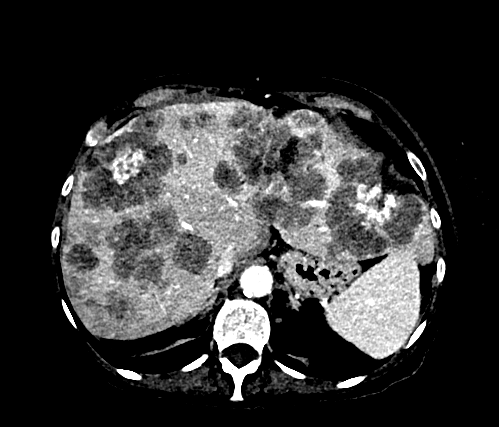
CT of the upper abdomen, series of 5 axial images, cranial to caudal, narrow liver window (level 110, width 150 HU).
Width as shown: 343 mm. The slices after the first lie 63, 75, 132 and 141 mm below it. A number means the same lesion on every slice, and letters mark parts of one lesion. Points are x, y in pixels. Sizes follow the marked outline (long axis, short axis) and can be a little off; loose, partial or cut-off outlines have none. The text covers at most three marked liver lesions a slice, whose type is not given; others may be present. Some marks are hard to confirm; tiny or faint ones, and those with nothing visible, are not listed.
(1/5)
This slice shows seven marked areas, which belong to three liver lesions. (1a) Large hypoattenuating part mostly in the left hepatic lobe, at (271, 159). (1b) Hypoattenuating part mainly in the right lobe, 118 x 73 mm overall, at (127, 171). (2) 23 x 19 mm rounded hypoattenuating focal lesion in the right hepatic lobe, at (80, 256). Part 1a measures about 95 HU against about 135 HU in the liver around it. It is heterogeneous, ranging from about 50 to 155 HU.
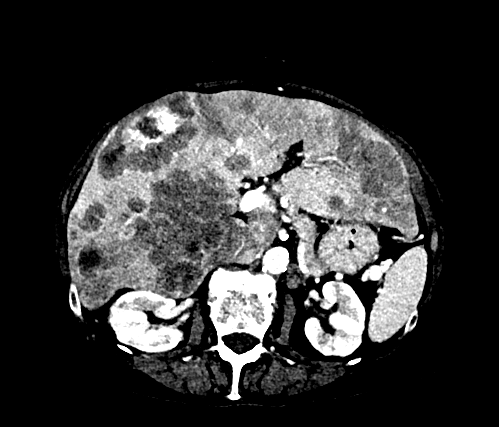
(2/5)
This slice shows nine marked areas, which belong to three liver lesions. (1a) Hypoattenuating part, 91 x 84 mm, in the liver, at (188, 225). (1b) Heterogeneous part, 80 x 42 mm, in the liver, at (148, 141). (1c) Large hypoattenuating part, in the left lobe, at (378, 173). Part 1a is hypoattenuating to the liver parenchyma by about 50 HU (85 versus 135 HU). It is heterogeneous, ranging from about 60 to 120 HU.
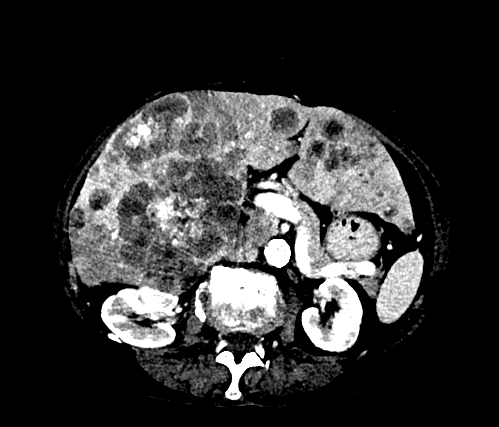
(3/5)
There are at least six marked areas on this slice; they are parts of at least two liver lesions. (1a) Hypoattenuating part in the liver, 139 x 93 mm overall, at (170, 230). (1b) Hypoattenuating part, in the left liver lobe, at (334, 156). (1c) Round hypoattenuating part, 20 x 18 mm, in the left lobe, at (284, 119). Part 1a is hypoattenuating to the liver parenchyma by about 35 HU (95 versus 130 HU). Its attenuation is heterogeneous, from about 55 to 155 HU.
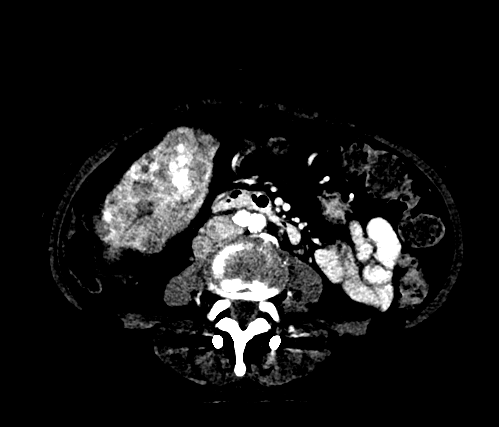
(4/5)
(1) There is a large oval lesion mainly in the right lobe, subcapsular. It is larger on the slices above. Its attenuation is heterogeneous. It lies at (160, 196).
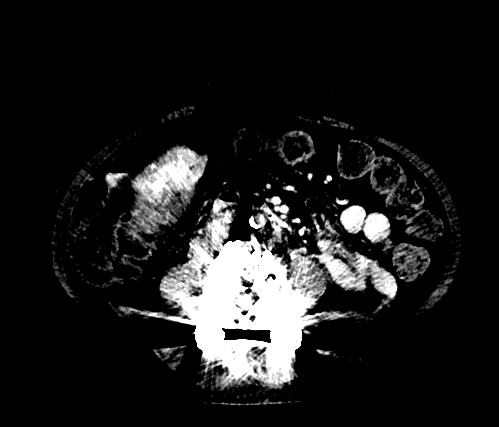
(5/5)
(1) A large mass is seen in the liver. This slice passes near its lower end. Its attenuation is heterogeneous. Position: (179, 170).
Impression: Marked liver lesions in both lobes; areas that are separate on one slice join above or below it.